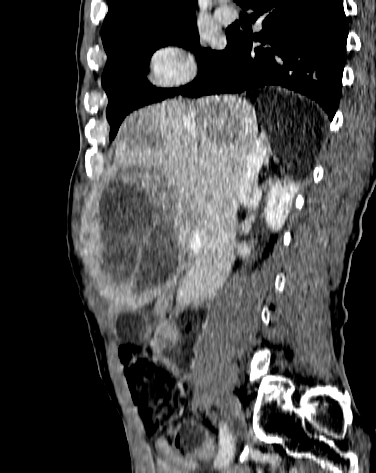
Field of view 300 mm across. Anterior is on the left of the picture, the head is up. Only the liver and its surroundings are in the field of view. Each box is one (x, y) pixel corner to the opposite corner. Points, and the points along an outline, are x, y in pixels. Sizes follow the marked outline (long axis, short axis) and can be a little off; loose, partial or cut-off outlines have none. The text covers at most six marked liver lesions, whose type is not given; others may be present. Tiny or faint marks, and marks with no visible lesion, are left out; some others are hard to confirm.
Portal venous liver CT, sagittal reformat, liver window, W 180 L 70.
{"findings": "This plane shows three marked areas, which belong to two liver lesions. (1a) Large hypoattenuating part in the liver, at (140, 213). (2) Oval hypoattenuating lesion in the liver, at (219, 121). Only its margin lies in this plane. (1b) 35 by 30 mm round hypoattenuating part in the liver, outline 137,115 146,115 146,117 149,118 153,127 159,130 162,138 162,144 159,149 130,149 127,143 124,142 123,139 121,139 120,135 122,128 126,123 129,122 129,120 136,118.", "appearance": "Part 1a measures about 45 HU against about 90 HU in the liver around it. It enhances only in part, measuring from about 25 to 80 HU.", "impression": "Multiple liver lesions. All are hypoattenuating to the liver."}